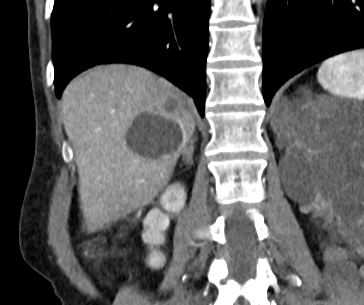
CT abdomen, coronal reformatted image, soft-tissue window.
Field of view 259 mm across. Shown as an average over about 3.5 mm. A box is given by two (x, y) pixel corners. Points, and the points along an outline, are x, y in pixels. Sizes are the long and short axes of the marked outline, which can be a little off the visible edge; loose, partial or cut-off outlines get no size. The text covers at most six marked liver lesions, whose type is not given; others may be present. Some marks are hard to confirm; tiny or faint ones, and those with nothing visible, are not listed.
Findings: One marked liver lesion appears as two separate parts on this plane. (1a) Hypoattenuating part, 4.1 x 3.3 cm, in the right lobe, within (127, 113)-(183, 159). (1b) 1.0 x 1.0 cm rounded hypoattenuating part in the right lobe, within (165, 98)-(177, 110). Part 1a is hypoattenuating to the liver parenchyma by about 80 HU (10 versus 90 HU). It is well defined.